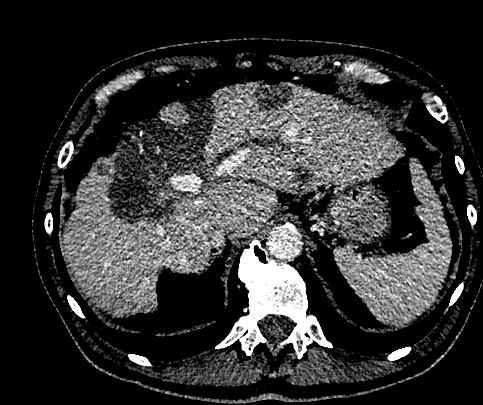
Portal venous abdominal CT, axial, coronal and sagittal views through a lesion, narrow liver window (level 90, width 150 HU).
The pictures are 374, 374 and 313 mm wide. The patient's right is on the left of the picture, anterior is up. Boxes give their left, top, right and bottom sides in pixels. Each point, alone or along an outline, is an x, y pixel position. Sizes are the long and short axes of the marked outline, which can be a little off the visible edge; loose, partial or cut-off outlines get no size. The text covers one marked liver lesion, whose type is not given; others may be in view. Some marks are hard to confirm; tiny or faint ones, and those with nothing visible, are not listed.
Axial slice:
Oval poorly enhancing, hypoattenuating lesion in the left lobe, subcapsular, about 2.9 x 2.2 cm. It measures about 55 HU against about 95 HU in the liver around it. Location on the image: left=255, top=82, right=291, bottom=109.
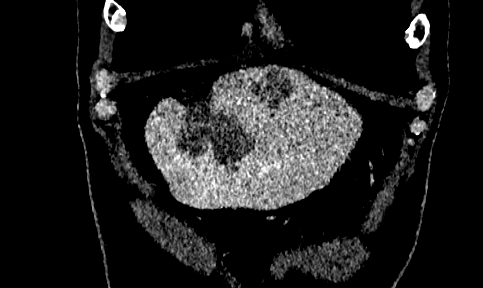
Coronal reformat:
3.1 x 2.9 cm. Position: left=254, top=69, right=291, bottom=108.
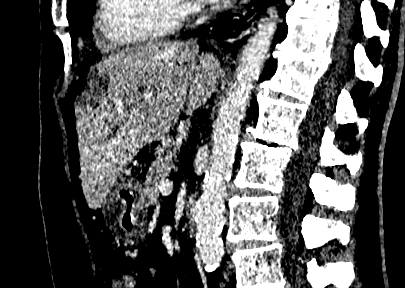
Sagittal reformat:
3.3 x 2.2 cm. Its bounding box is left=76, top=69, right=109, bottom=108.
Conclusion: The lesion has a longest axial diameter of 29 mm over all slices, spans 31 mm from top to bottom and holds about 10 mL.